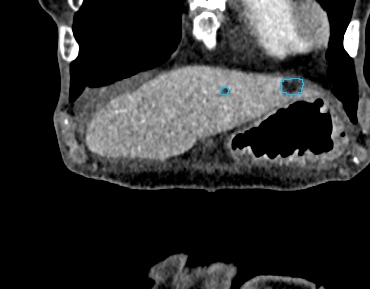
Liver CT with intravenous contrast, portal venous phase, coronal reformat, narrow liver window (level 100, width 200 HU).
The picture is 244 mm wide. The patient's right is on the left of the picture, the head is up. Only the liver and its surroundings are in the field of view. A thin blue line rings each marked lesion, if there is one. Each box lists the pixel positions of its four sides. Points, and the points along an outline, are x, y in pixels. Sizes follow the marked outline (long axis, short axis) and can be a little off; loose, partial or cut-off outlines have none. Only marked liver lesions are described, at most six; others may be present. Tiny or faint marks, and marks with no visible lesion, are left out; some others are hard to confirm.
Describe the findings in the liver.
Two focal liver lesions are marked on this plane. (1) 14 x 10 mm ovoid hypoattenuating lesion in the left liver lobe, at (293, 86). (2) Hypoattenuating lesion, 5 mm, in the left lobe, at (224, 90). At this size, lesion 2 is too small to characterize.
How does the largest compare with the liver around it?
Lesion 1's attenuation is about 30 HU; the adjacent liver is about 115 HU.